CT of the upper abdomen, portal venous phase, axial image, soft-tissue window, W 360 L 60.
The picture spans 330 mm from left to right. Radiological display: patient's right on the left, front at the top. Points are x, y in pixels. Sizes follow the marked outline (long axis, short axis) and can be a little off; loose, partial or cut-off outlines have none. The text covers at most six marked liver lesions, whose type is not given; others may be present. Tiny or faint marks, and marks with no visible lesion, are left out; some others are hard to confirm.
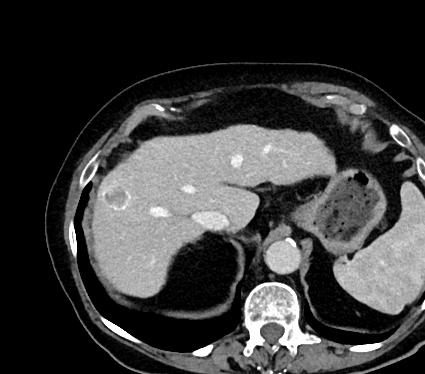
There is a hypoattenuating lesion in the right liver lobe, measuring about 18 by 14 mm. Its attenuation is about 100 HU; the adjacent liver is about 130 HU.